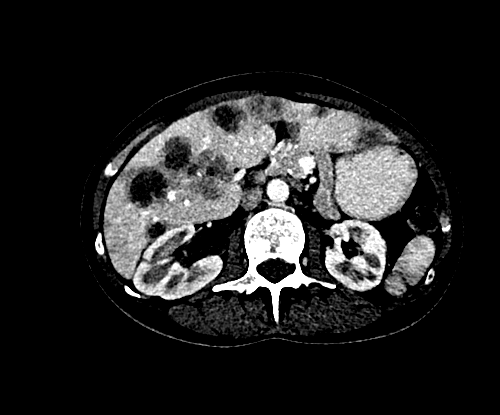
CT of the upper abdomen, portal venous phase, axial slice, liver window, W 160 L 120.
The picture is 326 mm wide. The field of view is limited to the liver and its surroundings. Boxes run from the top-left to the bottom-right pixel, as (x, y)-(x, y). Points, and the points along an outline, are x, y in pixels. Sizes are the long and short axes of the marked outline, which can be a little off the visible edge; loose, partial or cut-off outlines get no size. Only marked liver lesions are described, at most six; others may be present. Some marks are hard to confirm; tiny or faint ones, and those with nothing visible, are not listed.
This slice shows six marked areas, which belong to five liver lesions. (1) Lobulated hypoattenuating lesion, 69 by 39 mm overall, mostly in the right hepatic lobe, within (128, 137)-(230, 207). (2a) Hypoattenuating part, in the liver, at (229, 118). It is larger on the slices above. (3) Ovoid hypoattenuating lesion in the left liver lobe, at (365, 138). This slice passes near its lower end. (4) Round hypoattenuating lesion, 12 by 10 mm, in the right liver lobe, within (147, 222)-(164, 238). (2b) Hypoattenuating part, in the liver, at (292, 127). This slice passes near its lower end. (5) 9 by 6 mm hypoattenuating focal lesion in the left lobe, subcapsular, within (314, 107)-(326, 115). Lesion 5 is too small to characterize. Lesion 1 is hypoattenuating to the liver parenchyma by about 70 HU (80 versus 150 HU). It enhances only in part. Its outline is notched, as when neighboring lesions touch.